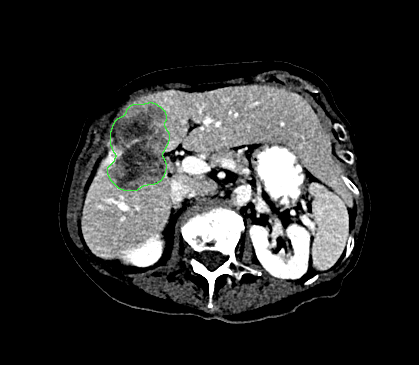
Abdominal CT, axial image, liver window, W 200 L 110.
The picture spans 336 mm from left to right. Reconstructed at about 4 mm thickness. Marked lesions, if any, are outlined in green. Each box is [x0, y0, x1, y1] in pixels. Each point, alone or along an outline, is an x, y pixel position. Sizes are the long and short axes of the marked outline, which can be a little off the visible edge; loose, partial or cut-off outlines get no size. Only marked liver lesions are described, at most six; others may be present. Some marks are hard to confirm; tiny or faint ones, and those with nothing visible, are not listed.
FINDINGS: A hypoattenuating mass lesion is seen in the liver; it measures about 73 by 48 mm on this slice. Its attenuation is about 80 HU; the adjacent liver is about 135 HU. Its attenuation is heterogeneous, from about 40 to 115 HU.
Impression: Hypoattenuating mass lesion in the liver, up to 7.3 cm here.